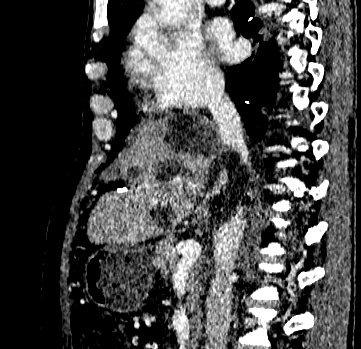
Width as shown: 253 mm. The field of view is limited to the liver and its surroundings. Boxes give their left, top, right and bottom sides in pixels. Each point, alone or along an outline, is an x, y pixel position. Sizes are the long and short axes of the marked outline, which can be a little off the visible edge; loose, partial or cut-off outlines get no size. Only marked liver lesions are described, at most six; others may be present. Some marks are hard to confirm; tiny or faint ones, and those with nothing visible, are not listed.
Liver CT, portal venous phase, sagittal reformat, liver window, W 180 L 90.
Findings: Three focal liver lesions are marked on this plane. (1) Hypoattenuating mass in the liver, 55 by 38 mm overall, outline (182, 114) (191, 114) (203, 123) (215, 128) (221, 147) (217, 153) (211, 156) (191, 157) (188, 161) (190, 174) (186, 179) (176, 176) (167, 182) (160, 182) (156, 177) (157, 165) (159, 161) (164, 160) (168, 156) (163, 142) (164, 127) (169, 118) (181, 116). (2) Rounded poorly enhancing, hypoattenuating lesion, 17 by 16 mm, in the liver, outline (166, 205) (168, 205) (173, 211) (173, 217) (168, 227) (161, 227) (158, 226) (152, 219) (151, 211) (153, 208) (165, 207). (3) 8 mm hypoattenuating lesion in the left lobe, outline (131, 167) (135, 167) (139, 171) (136, 176) (132, 176) (129, 172). Lesion 1's attenuation is about 40 HU; the adjacent liver is about 90 HU. It enhances only in part, measuring from about 10 to 80 HU. Its outline is notched, as when neighboring lesions touch.
Impression: Multiple liver lesions, up to 5.5 cm here. All are hypoattenuating to the liver.